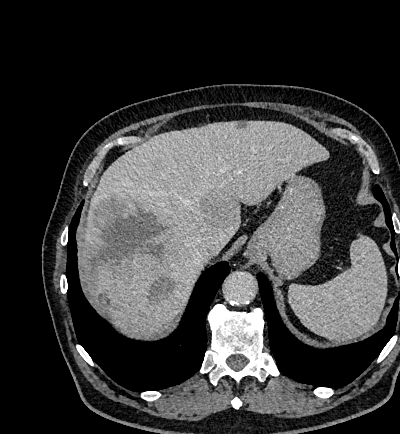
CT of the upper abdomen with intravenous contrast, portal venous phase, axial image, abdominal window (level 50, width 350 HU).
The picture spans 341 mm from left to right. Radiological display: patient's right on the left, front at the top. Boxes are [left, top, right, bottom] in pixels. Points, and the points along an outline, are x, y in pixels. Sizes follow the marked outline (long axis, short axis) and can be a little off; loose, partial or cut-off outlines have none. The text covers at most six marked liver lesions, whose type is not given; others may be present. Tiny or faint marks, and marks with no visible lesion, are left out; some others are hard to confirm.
This slice shows three marked liver lesions. (1) Large hypoattenuating mass, mainly in the right lobe, at (137, 270). (2) Round hypoattenuating lesion, 39 x 35 mm, mainly in the left lobe, within [199, 190, 238, 229]. (3) 10 x 8 mm hypoattenuating focal lesion in the left liver lobe, within [236, 120, 246, 128]. Lesion 1's attenuation is about 70 HU; the adjacent liver is about 95 HU. It is partially enhancing, ranging from about 25 to 100 HU.